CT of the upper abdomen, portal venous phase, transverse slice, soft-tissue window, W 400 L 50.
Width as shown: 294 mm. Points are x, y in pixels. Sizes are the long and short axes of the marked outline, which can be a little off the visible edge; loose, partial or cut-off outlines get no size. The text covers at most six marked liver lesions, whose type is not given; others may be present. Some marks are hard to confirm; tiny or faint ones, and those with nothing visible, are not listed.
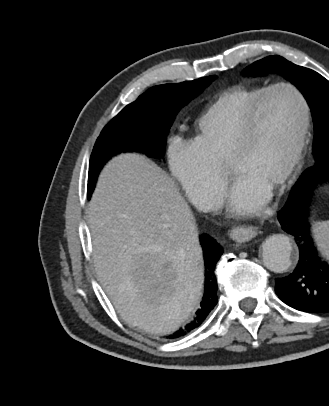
Description: Hypoattenuating mass lesion in the right hepatic lobe, toward the back. It is larger on the slices below. It is hypoattenuating to the liver parenchyma by about 25 HU (75 versus 100 HU). Position: (155, 278).
IMPRESSION: Hypoattenuating mass lesion in the right hepatic lobe on this slice.